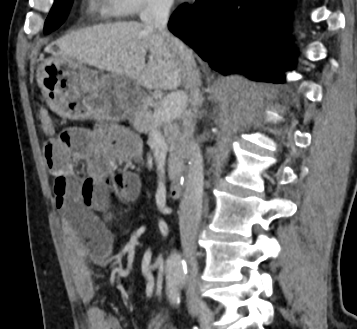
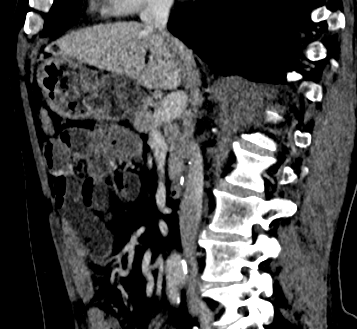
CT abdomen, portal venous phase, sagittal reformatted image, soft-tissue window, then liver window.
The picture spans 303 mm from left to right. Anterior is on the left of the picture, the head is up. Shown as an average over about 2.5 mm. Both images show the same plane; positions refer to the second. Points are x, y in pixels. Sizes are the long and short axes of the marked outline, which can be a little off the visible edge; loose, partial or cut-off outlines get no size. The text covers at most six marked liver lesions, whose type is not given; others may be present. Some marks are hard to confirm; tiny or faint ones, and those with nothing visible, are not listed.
- Findings: There is a hypoattenuating lesion in the left hepatic lobe, measuring about 9 x 7 mm. At this size it is too small to characterize.
- Position: It lies at (55, 47).
- Impression: Hypoattenuating lesion in the left hepatic lobe, up to 9 mm here.